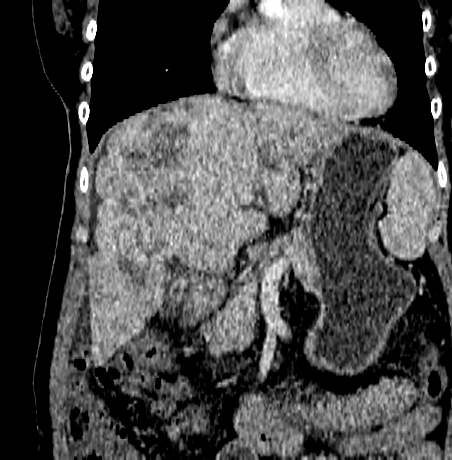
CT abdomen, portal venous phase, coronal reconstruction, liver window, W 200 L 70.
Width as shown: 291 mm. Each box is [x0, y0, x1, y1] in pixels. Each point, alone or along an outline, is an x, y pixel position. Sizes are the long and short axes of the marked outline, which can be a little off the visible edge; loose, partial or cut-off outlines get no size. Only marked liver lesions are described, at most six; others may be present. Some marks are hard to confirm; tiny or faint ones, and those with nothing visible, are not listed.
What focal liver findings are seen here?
This plane shows at least three marked areas, which belong to at least two liver lesions. (1a) Large hypoattenuating part in the liver, at (162, 150). (2) Hypoattenuating mass, in the liver, at (275, 157). (1b) Hypoattenuating part, in the right lobe, at (125, 266).
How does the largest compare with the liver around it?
Part 1a's attenuation is about 65 HU; the adjacent liver is about 95 HU. It is partially enhancing, ranging from about 35 to 95 HU. Its outline is notched, as when neighboring lesions touch.